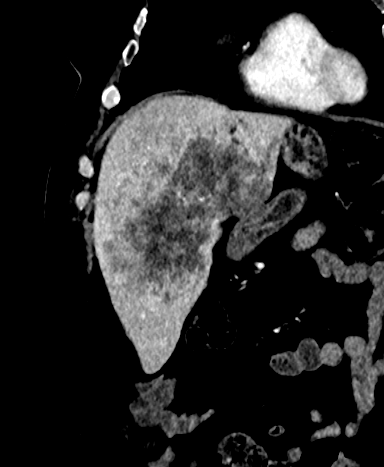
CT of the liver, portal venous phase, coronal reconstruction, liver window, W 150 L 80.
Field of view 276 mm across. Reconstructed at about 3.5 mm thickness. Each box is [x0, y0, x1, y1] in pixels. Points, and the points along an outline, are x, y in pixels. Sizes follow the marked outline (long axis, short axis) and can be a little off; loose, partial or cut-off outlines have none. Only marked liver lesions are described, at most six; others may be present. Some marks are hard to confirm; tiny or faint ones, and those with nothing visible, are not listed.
- Findings: This plane shows a large lobulated hypoattenuating lesion in the liver.
- Appearance: Its attenuation is about 60 HU; the adjacent liver is about 100 HU. It is partially enhancing, ranging from about 35 to 95 HU. It may consist of adjoining lesions.
- Position: (155, 252).
- Impression: Large lobulated hypoattenuating lesion in the liver on this plane.